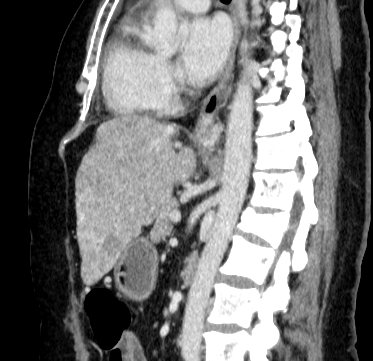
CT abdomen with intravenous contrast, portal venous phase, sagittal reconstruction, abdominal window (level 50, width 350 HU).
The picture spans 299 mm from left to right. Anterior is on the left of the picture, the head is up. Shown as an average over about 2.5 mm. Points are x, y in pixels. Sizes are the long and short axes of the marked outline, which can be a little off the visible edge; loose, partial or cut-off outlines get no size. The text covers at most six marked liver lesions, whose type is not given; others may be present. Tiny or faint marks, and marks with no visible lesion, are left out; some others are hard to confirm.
On this image: There is a rounded hypoattenuating lesion in the left hepatic lobe, measuring about 1.6 x 1.4 cm. Its attenuation is about 80 HU; the adjacent liver is about 115 HU.
Summary: Rounded hypoattenuating lesion in the left hepatic lobe, up to 1.6 cm here.